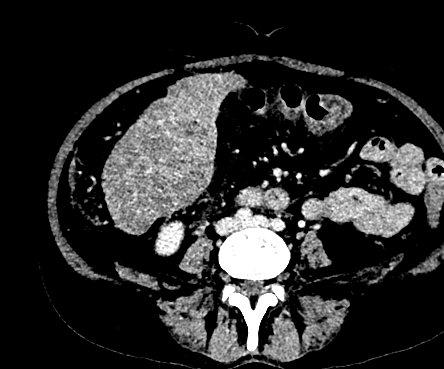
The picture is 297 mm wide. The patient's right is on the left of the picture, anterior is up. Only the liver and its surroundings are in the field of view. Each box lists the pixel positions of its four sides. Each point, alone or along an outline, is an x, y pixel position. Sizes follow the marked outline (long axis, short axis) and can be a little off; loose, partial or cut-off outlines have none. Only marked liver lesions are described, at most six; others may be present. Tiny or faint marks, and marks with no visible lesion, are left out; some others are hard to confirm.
Liver CT, axial slice, liver window.
Description: There is a hypoattenuating lesion in the liver. It is hypoattenuating to the liver parenchyma by about 20 HU (45 versus 65 HU). Position: (193, 129).
IMPRESSION: Hypoattenuating lesion in the liver.